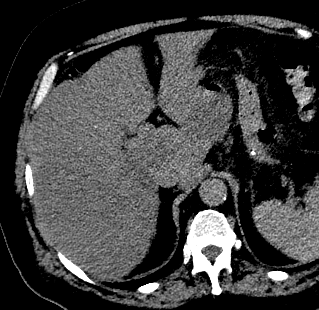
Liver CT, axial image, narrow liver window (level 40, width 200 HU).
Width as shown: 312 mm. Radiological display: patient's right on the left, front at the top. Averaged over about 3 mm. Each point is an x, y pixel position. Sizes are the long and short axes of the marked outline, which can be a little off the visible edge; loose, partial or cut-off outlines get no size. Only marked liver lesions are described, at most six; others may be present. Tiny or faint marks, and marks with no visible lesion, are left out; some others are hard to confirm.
Description: This slice shows a lesion in the left lobe, abutting the liver capsule, about 49 by 33 mm. Position: (209, 114).
Conclusion: Lesion in the left lobe, up to 4.9 cm here.